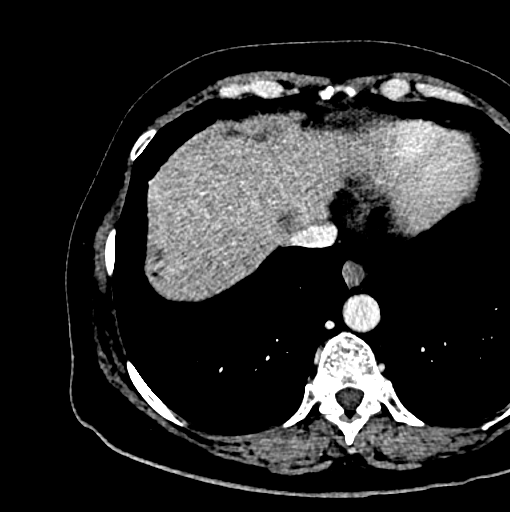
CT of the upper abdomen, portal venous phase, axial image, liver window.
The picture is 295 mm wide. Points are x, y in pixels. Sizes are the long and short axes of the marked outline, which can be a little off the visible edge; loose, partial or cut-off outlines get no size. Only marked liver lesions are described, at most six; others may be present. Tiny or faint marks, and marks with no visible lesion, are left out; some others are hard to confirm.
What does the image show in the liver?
This slice shows a hypoattenuating lesion in the liver.
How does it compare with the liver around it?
It measures about 55 HU against about 80 HU in the liver around it.
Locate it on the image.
Position: (289, 221).